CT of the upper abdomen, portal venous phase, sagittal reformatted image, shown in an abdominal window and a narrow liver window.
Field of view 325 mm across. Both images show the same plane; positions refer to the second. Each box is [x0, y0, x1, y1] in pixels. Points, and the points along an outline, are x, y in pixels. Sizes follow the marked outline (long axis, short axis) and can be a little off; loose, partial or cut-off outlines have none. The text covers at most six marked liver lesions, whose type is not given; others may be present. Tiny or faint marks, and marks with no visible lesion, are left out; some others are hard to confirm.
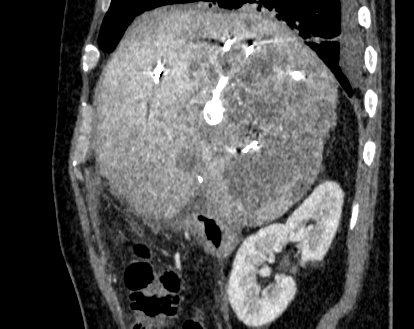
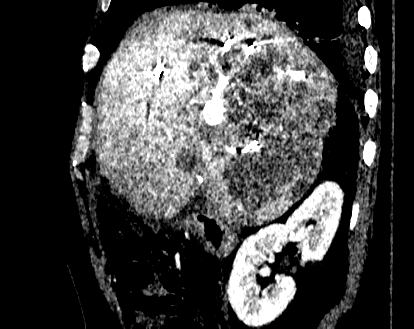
{"findings": "This plane shows two marked areas that join into one lesion outside it. (1a) Large heterogeneous part in the right liver lobe, subcapsular, at (273, 120). (1b) 19 by 18 mm poorly enhancing, hypoattenuating part in the liver, outline 182,150 189,150 190,152 197,155 198,163 194,171 184,171 177,165 178,154.", "appearance": "Part 1a's attenuation is heterogeneous, from about 30 to 175 HU. Its outline is notched, as when neighboring lesions touch. It contains markedly hyperattenuating material (over 1000 HU) at (215, 110)."}